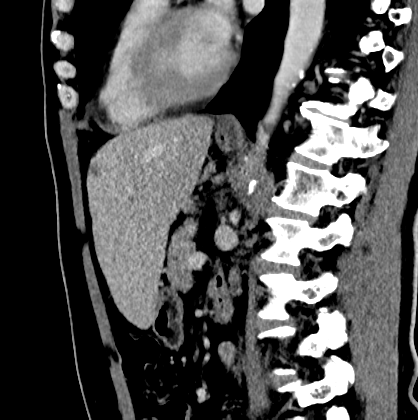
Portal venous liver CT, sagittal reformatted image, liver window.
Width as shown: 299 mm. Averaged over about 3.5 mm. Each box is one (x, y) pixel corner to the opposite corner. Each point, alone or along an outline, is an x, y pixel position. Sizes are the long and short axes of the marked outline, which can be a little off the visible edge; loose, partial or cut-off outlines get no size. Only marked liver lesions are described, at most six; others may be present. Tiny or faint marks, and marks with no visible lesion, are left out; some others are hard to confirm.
FINDINGS: There is a hypoattenuating focal lesion in the left lobe, measuring about 0.8 cm. It is too small to characterize. It lies within (90, 166) to (99, 175).
IMPRESSION: Hypoattenuating focal lesion in the left lobe, up to 8 mm here.